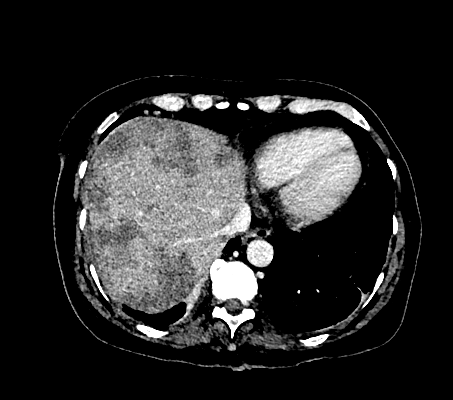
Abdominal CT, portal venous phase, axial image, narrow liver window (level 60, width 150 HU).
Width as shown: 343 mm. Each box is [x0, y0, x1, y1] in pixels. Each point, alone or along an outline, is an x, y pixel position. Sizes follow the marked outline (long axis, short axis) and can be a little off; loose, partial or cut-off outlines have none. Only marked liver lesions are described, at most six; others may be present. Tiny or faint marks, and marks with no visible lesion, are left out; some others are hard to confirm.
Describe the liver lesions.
One marked liver lesion appears as at least four separate parts on this slice. (1a) Large hypoattenuating part, in the liver, at (178, 151). (1b) Large lobulated slightly hypoattenuating part mainly in the right lobe, at (162, 274). (1c) 3.9 x 2.4 cm hypoattenuating part in the right lobe, outline 121,219 131,220 137,225 140,231 140,234 129,243 124,251 109,245 98,245 91,240 90,234 94,228 101,225 113,226. (1d) Hypoattenuating part, in the right liver lobe, at (96, 192).
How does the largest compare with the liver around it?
Part 1a measures about 60 HU against about 80 HU in the liver around it. Its outline is notched, as when neighboring lesions touch.